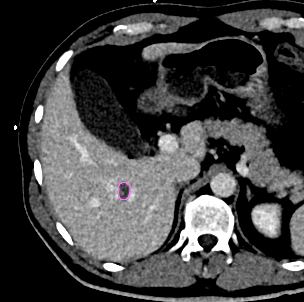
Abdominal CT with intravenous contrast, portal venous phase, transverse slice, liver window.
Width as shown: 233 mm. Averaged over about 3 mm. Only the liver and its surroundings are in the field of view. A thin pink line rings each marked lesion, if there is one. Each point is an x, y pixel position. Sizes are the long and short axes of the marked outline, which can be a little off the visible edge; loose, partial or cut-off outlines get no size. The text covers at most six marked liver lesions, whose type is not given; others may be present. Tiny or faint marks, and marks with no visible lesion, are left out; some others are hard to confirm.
This slice shows a hypoattenuating, poorly enhancing lesion in the right lobe, about 12 by 8 mm. It measures about 55 HU against about 120 HU in the liver around it. It is well defined.